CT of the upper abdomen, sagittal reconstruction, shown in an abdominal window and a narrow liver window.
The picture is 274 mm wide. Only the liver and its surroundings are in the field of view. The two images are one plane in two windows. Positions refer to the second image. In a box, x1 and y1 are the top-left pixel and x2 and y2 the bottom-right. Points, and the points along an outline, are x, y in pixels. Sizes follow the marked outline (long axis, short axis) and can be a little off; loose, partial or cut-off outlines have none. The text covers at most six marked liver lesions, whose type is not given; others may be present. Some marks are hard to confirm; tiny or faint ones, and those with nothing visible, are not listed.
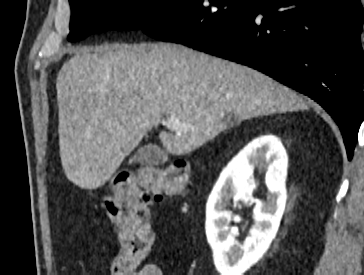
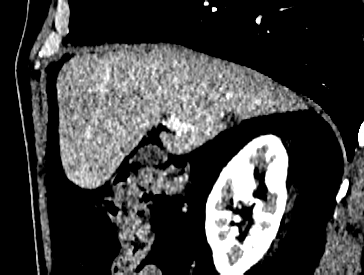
Description: There is a hypoattenuating focal lesion in the right hepatic lobe, subcapsular, measuring about 13 x 12 mm. It is hypoattenuating to the liver parenchyma by about 60 HU (15 versus 75 HU). It is well circumscribed. It lies within x1=222 y1=111 x2=238 y2=126.
Conclusion: Hypoattenuating focal lesion in the right hepatic lobe, up to 1.3 cm here.